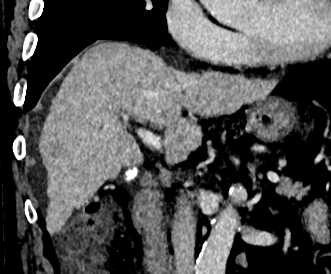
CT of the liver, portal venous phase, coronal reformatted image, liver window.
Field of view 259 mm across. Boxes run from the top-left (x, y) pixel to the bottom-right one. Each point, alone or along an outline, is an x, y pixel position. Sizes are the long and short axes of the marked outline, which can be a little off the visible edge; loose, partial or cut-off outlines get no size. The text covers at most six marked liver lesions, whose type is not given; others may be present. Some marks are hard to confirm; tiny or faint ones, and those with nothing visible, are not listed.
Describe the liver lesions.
There is a hypoattenuating lesion in the right hepatic lobe, measuring about 16 x 14 mm.
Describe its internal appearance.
Its attenuation is about 80 HU; the adjacent liver is about 100 HU.
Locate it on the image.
Position: (48, 141) to (65, 158).